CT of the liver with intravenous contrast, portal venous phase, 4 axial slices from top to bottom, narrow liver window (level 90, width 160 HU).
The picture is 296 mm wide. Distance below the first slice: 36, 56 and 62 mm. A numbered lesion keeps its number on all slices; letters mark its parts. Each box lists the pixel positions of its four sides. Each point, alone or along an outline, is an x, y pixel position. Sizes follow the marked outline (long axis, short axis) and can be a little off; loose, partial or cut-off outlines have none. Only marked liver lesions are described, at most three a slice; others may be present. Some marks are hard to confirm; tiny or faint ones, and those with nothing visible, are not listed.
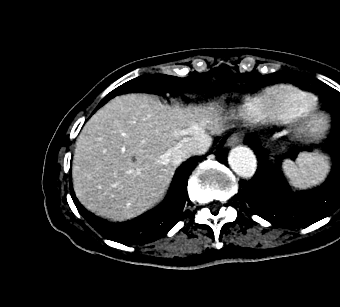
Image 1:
(1) There is a hypoattenuating lesion in the right lobe, measuring about 0.4 cm. At this size it is too small to characterize. Its bounding box is left=132, top=157, right=135, bottom=161.
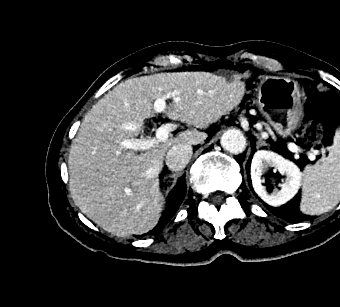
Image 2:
(2) Poorly enhancing, hypoattenuating focal lesion in the left lobe, subcapsular. Its attenuation is about 55 HU; the adjacent liver is about 115 HU. Its margin is well defined. Location on the image: (228, 75).
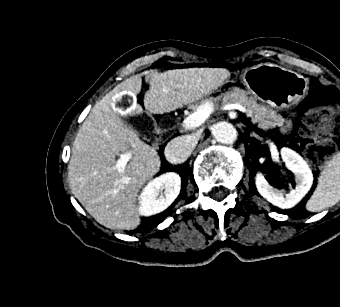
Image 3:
(3) A poorly enhancing, hypoattenuating lesion is seen in the right lobe, anteriorly. It measures about 50 HU against about 115 HU in the liver around it. Its margin is well defined. It lies at (124, 102).
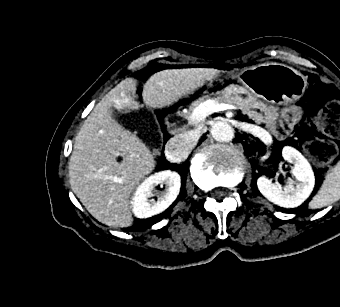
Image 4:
(4) This slice shows a hypoattenuating focal lesion in the right lobe, about 0.5 cm. It is too small to characterize. It lies within left=116, top=156, right=122, bottom=162.
Conclusion: Four marked liver lesions are seen on these slices in both lobes.